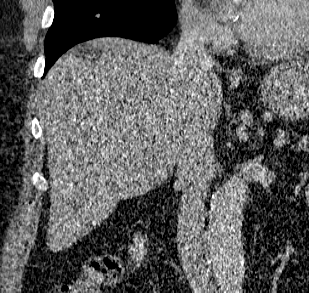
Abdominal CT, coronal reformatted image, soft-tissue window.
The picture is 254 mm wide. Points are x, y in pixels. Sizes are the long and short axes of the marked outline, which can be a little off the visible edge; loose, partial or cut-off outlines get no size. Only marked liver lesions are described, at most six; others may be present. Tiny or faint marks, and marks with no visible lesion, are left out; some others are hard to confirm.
FINDINGS: An oval hypoattenuating focal lesion is seen in the right hepatic lobe, abutting the liver capsule; it measures about 23 by 16 mm on this plane. Its attenuation is about 5 HU; the adjacent liver is about 65 HU.
Summary: Oval hypoattenuating focal lesion, 2.3 cm, in the right hepatic lobe.